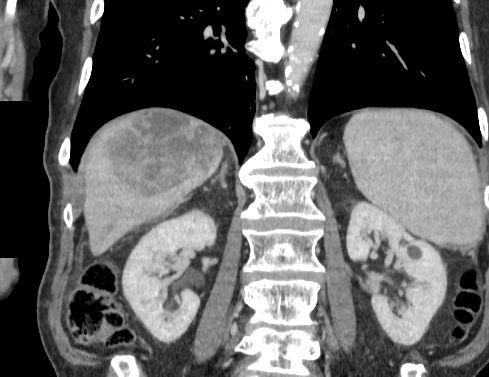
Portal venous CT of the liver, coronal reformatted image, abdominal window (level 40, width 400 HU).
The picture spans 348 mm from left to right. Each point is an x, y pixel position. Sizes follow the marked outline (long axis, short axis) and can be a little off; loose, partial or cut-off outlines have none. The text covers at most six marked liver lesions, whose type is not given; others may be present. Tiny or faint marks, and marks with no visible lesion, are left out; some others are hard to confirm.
Description: This plane shows a hypoattenuating mass in the right hepatic lobe, subcapsular, about 81 by 61 mm. It is hypoattenuating to the liver parenchyma by about 50 HU (60 versus 110 HU). It enhances only in part, measuring from about 25 to 90 HU.
IMPRESSION: Hypoattenuating mass, 8.1 cm, in the right hepatic lobe.